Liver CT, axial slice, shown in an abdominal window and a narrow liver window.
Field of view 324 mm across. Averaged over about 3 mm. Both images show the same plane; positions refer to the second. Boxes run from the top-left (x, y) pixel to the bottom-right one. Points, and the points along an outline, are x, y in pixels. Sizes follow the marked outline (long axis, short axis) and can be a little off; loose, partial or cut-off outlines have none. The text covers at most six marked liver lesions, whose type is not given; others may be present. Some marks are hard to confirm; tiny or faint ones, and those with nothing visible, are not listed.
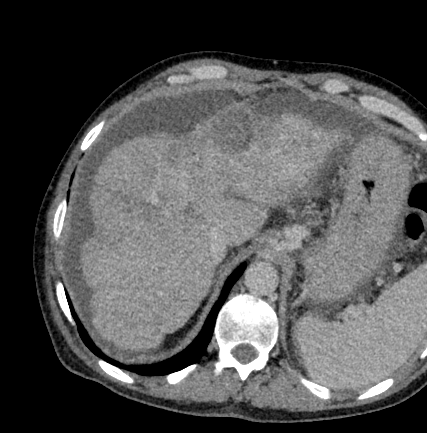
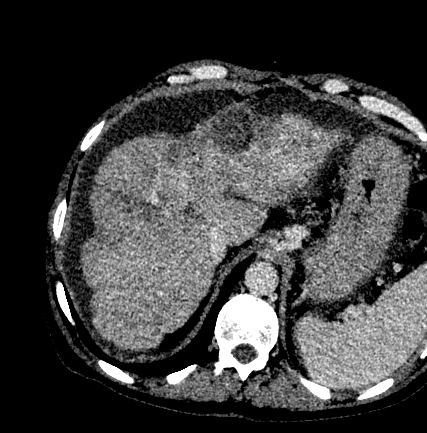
Description: A hypoattenuating lesion is seen in the left lobe; it measures about 3.6 x 3.4 cm on this slice. It is hypoattenuating to the liver parenchyma by about 30 HU (45 versus 75 HU). Its outline runs through 227,107 239,108 247,113 249,116 253,129 253,139 246,149 237,152 224,151 214,143 210,136 211,120 216,113.
Summary: Hypoattenuating lesion in the left lobe, 3.6 cm on this slice.